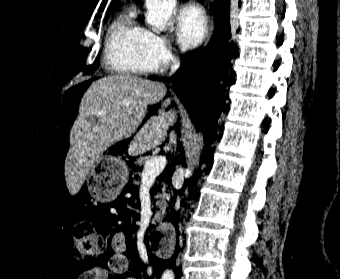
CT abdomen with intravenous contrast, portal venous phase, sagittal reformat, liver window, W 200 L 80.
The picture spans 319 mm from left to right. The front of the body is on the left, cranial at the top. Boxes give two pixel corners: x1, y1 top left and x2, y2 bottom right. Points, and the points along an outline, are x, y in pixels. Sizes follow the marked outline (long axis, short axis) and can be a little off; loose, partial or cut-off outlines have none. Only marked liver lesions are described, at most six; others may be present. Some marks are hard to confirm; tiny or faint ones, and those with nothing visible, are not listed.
Findings: This plane shows a hypoattenuating lesion in the left lobe, about 12 by 11 mm. It is hypoattenuating to the liver parenchyma by about 30 HU (65 versus 95 HU). It lies within x1=87 y1=115 x2=99 y2=125.
Summary: Hypoattenuating lesion in the left lobe, 1.2 cm on this plane.